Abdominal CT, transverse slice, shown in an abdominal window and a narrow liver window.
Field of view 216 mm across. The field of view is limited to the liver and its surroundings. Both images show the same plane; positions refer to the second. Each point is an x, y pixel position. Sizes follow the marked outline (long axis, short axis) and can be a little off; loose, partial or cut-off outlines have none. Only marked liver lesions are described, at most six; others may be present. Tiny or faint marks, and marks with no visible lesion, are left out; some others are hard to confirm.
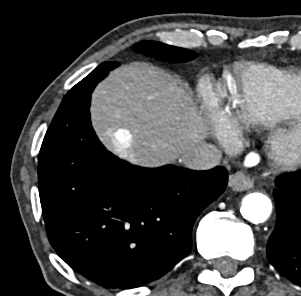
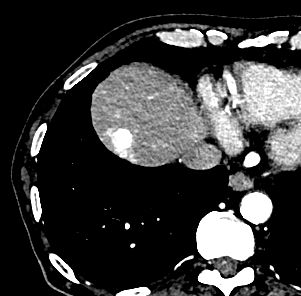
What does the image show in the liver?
This slice shows a hyperattenuating focal lesion in the right hepatic lobe, abutting the liver capsule, about 1.9 x 1.4 cm.
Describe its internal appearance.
It is hyperattenuating to the liver parenchyma by about 130 HU (205 versus 75 HU).